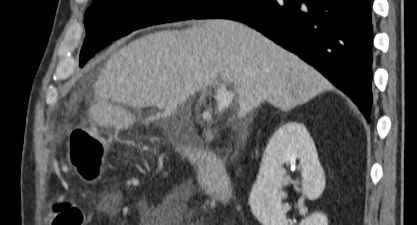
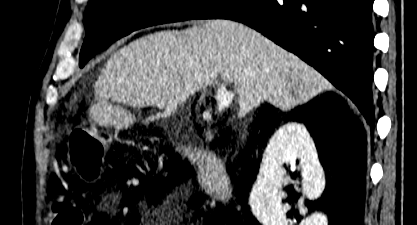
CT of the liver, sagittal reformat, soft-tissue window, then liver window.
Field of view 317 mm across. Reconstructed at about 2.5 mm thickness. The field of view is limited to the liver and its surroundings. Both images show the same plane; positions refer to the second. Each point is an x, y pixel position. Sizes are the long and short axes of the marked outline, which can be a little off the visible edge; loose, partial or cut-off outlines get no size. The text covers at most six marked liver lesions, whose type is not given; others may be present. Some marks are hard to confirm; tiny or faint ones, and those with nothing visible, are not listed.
FINDINGS: Slightly hypoattenuating mass lesion in the right lobe, posteriorly. Its attenuation is about 75 HU; the adjacent liver is about 90 HU. Position: (294, 84).
IMPRESSION: Slightly hypoattenuating mass lesion in the right lobe.